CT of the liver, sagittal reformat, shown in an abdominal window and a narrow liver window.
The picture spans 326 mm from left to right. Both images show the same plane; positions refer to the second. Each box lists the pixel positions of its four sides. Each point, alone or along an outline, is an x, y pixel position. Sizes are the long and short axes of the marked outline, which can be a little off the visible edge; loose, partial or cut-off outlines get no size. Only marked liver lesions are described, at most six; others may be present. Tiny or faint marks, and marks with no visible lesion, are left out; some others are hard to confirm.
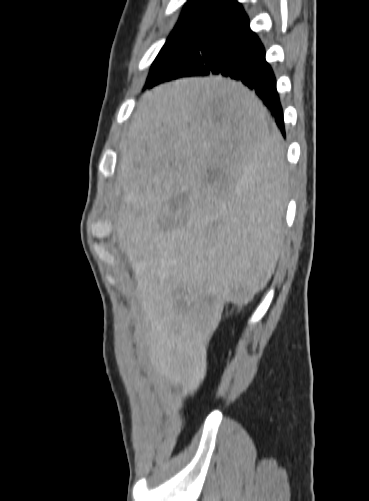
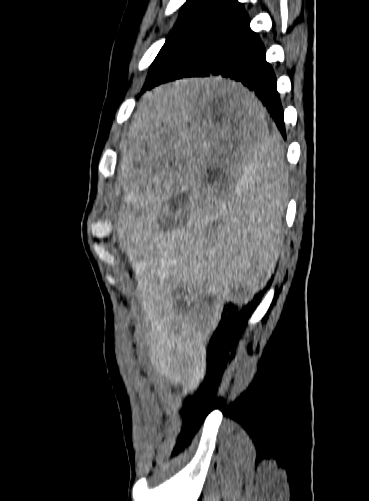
Description: At least three marked liver lesions are seen on this plane. (1) Large slightly hypoattenuating mass in the right liver lobe, at (188, 155). (2) Slightly hypoattenuating lesion, in the right lobe, at (194, 306). (3) 21 by 16 mm hypoattenuating lesion in the right lobe, posteriorly, outline (231, 283) (243, 283) (244, 285) (247, 285) (247, 287) (250, 290) (250, 296) (246, 298) (245, 300) (236, 300) (235, 298) (233, 298) (232, 295) (230, 294). Lesion 1's attenuation is about 65 HU; the adjacent liver is about 80 HU.
Summary: Multiple liver lesions in the right lobe. All are hypoattenuating to the liver.